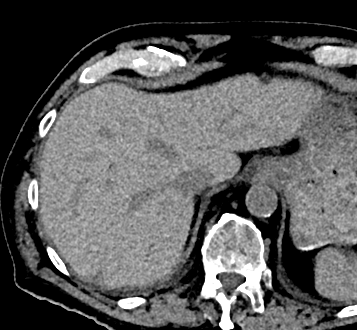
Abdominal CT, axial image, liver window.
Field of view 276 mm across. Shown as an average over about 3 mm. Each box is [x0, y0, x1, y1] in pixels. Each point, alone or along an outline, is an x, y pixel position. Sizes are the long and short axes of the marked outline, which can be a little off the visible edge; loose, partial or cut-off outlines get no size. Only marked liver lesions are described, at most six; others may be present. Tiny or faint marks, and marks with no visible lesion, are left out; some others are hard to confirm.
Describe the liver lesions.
Hypoattenuating lesion in the left liver lobe, about 0.8 cm.
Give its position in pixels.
Position: [260, 74, 269, 84].